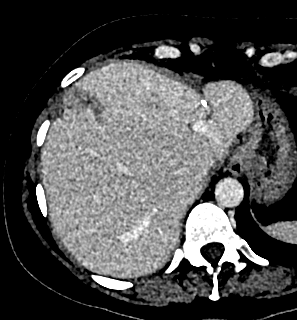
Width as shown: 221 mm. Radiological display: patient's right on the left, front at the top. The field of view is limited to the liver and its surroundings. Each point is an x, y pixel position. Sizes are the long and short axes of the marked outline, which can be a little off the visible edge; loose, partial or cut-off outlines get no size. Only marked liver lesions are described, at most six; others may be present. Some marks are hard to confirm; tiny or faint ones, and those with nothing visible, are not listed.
CT of the upper abdomen with intravenous contrast, portal venous phase, transverse slice, liver window, W 150 L 90.
On this image: This slice shows a hypoattenuating lesion in the right hepatic lobe, anteriorly. This slice passes near its upper end. Its attenuation is about 75 HU; the adjacent liver is about 110 HU. Position: (81, 99).
Conclusion: Hypoattenuating lesion in the right hepatic lobe.